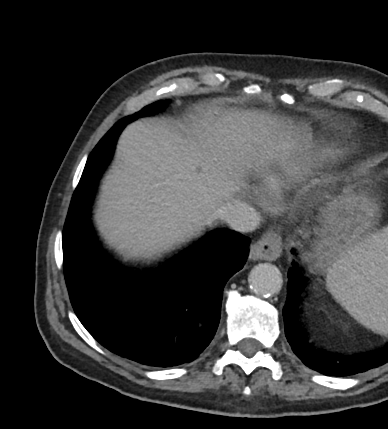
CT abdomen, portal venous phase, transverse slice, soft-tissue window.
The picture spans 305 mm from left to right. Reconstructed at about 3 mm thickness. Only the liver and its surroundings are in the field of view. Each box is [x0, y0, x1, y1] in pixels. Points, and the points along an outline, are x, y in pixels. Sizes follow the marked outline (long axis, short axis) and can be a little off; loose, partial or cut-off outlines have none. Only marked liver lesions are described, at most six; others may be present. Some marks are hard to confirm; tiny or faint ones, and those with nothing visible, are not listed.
FINDINGS: Hypoattenuating focal lesion in the liver, about 6 mm. It is too small to characterize. Position: [196, 166, 201, 172].
IMPRESSION: Hypoattenuating focal lesion, 6 mm, in the liver.